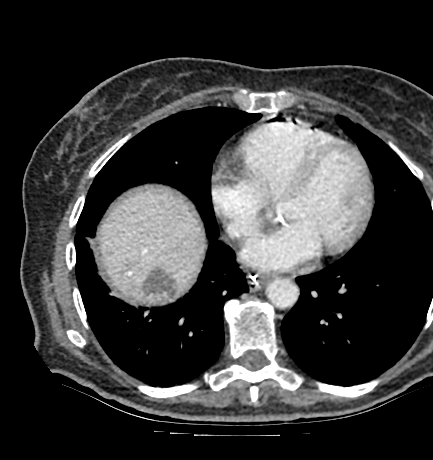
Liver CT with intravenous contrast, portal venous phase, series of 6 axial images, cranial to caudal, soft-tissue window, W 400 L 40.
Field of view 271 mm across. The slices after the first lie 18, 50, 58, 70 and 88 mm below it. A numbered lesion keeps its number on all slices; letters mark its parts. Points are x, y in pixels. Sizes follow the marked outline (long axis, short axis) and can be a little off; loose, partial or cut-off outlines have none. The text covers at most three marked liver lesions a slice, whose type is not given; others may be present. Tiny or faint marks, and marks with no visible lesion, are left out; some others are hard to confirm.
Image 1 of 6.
(1) Hypoattenuating focal lesion in the right hepatic lobe, about 2.1 x 1.8 cm. Its attenuation is about 35 HU; the adjacent liver is about 125 HU. Its margin is well defined.
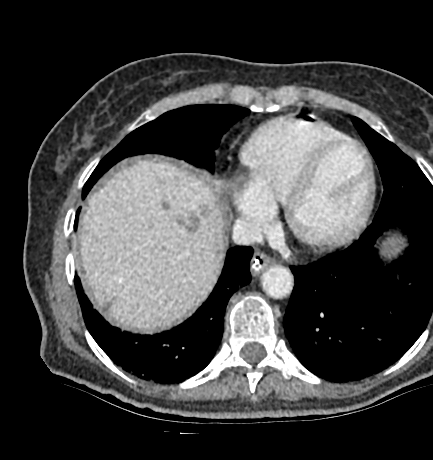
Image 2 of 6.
This slice shows three marked liver lesions. (2) Hypoattenuating lesion in the liver, at (191, 222). It is larger on the slices below. (3) Hypoattenuating focal lesion, 0.6 cm, in the liver, at (165, 205). (4) Hypoattenuating lesion, 0.5 cm, in the right hepatic lobe, toward the back, at (106, 306). Lesions 3 and 4 are too small to characterize. Lesion 2 is hypoattenuating to the liver parenchyma by about 55 HU (75 versus 130 HU).
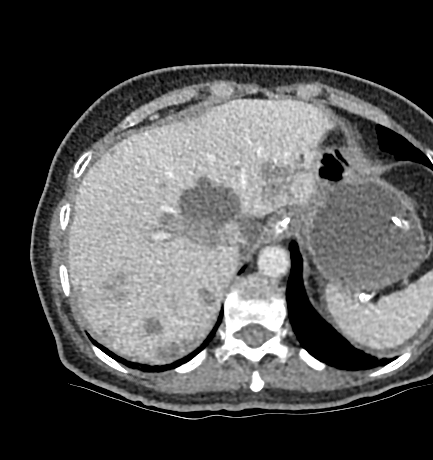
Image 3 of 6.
Six marked liver lesions are seen on this slice. (2) Hypoattenuating lesion, 5.1 x 4.6 cm, in the liver, at (205, 211). (5) 2.3 x 1.8 cm oval hypoattenuating focal lesion mainly in the left lobe, at (275, 178). (6) 1.9 x 1.6 cm hypoattenuating focal lesion in the right hepatic lobe, at (116, 290). Lesion 2 is hypoattenuating to the liver parenchyma by about 95 HU (35 versus 130 HU). It enhances only in part, measuring from about 0 to 85 HU.
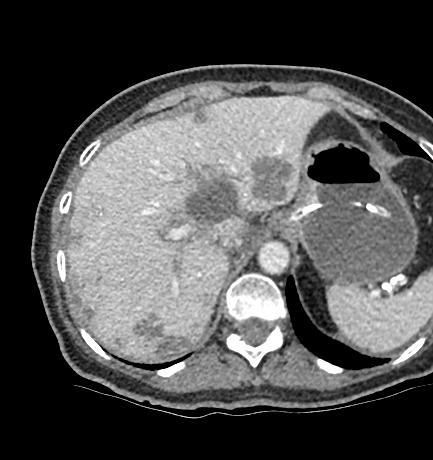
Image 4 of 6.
Seven marked liver lesions are seen on this slice. (2) Hypoattenuating lesion, in the liver, at (212, 202). (5) 3.1 x 3.0 cm rounded hypoattenuating, poorly enhancing mass in the liver, at (271, 176). (7) Hypoattenuating, poorly enhancing lesion, 1.8 x 1.6 cm, in the right hepatic lobe, posteriorly, at (150, 328). Lesion 2's attenuation is about 30 HU; the adjacent liver is about 120 HU. It enhances only in part, measuring from about 0 to 95 HU.
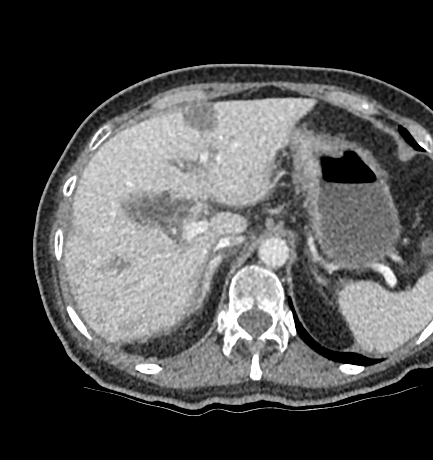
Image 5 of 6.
At least two marked liver lesions are seen on this slice. (8) Rounded hypoattenuating, poorly enhancing lesion, 2.1 x 1.8 cm, mostly in the left hepatic lobe, at (203, 118). (9) Hypoattenuating lesion in the right hepatic lobe, at (118, 264). Lesion 8 measures about 55 HU against about 135 HU in the liver around it. Its margin is well defined.
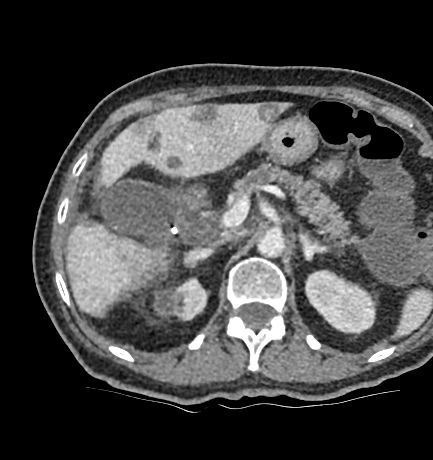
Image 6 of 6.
This slice shows at least three marked liver lesions. (8) 1.8 x 1.3 cm ovoid poorly enhancing, hypoattenuating lesion in the liver, abutting the liver capsule, at (205, 116). (10) Hypoattenuating focal lesion, 1.3 x 1.1 cm, in the left liver lobe, at (267, 112). (11) 0.8 cm hypoattenuating lesion in the liver, at (173, 162). Lesion 8 is hypoattenuating to the liver parenchyma by about 75 HU (50 versus 125 HU).
Conclusion: The scan holds more than 15 marked liver lesions in both lobes.